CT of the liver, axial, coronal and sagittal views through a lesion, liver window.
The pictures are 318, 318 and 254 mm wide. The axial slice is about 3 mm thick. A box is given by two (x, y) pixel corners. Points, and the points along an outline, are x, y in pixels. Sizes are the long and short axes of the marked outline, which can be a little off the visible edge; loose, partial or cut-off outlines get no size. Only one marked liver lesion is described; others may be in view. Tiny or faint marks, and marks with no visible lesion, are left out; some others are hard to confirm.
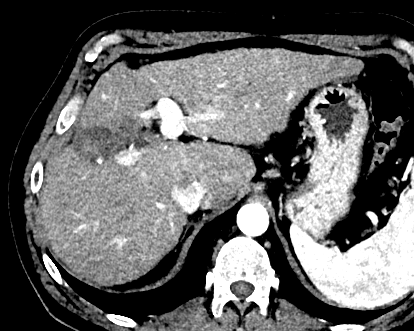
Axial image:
There is a hypoattenuating lesion in the right hepatic lobe. Its attenuation is about 35 HU; the adjacent liver is about 60 HU. Position: (95, 143).
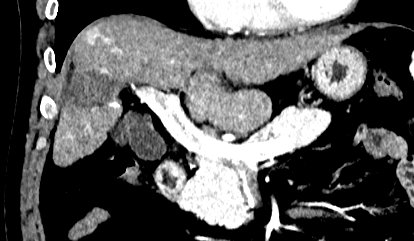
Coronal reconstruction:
4.0 x 3.0 cm. It lies within (70, 70)-(119, 108).
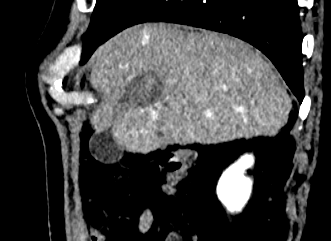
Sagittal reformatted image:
3.7 x 2.7 cm. Position: (119, 69)-(162, 107).
Summary: Hypoattenuating lesion in the right hepatic lobe.